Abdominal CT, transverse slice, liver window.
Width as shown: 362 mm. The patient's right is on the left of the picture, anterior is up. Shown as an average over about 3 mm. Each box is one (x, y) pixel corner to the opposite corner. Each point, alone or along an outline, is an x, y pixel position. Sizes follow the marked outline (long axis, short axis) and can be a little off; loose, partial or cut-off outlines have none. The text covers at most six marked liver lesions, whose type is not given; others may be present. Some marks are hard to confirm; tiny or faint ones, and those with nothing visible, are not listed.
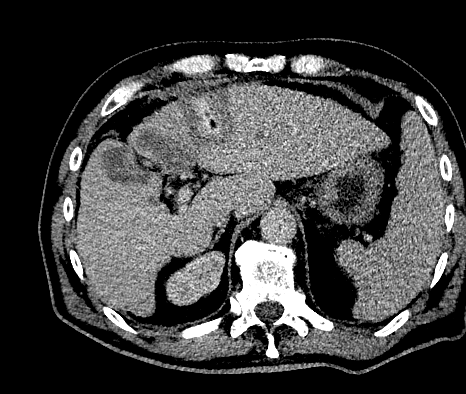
There are four marked areas on this slice; they are parts of two liver lesions. (1a) Round nearly isoattenuating part, 47 x 44 mm, in the liver, within (182, 91) to (232, 145). (1b) Hypoattenuating part, 45 x 28 mm, in the right hepatic lobe, within (99, 146) to (151, 184). (1c) Hypoattenuating part, 47 x 22 mm, mostly in the right hepatic lobe, within (135, 131) to (192, 171). (2) 5 mm hypoattenuating lesion in the right liver lobe, within (149, 197) to (154, 202). At this size, lesion 2 is too small to characterize. Part 1a measures about 60 HU against about 65 HU in the liver around it.